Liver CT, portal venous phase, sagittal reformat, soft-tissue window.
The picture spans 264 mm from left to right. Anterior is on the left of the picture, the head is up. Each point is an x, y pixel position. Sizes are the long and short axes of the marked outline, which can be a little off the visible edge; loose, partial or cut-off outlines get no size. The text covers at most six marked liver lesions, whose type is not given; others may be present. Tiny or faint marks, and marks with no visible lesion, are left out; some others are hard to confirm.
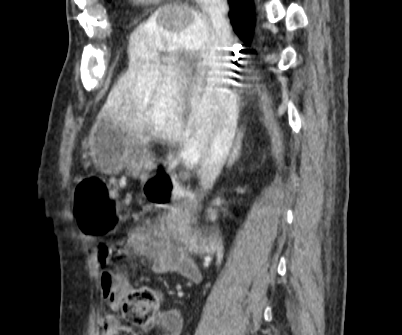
Description: There is a large lesion in the liver. It lies at (175, 77).
IMPRESSION: Large lesion in the liver.